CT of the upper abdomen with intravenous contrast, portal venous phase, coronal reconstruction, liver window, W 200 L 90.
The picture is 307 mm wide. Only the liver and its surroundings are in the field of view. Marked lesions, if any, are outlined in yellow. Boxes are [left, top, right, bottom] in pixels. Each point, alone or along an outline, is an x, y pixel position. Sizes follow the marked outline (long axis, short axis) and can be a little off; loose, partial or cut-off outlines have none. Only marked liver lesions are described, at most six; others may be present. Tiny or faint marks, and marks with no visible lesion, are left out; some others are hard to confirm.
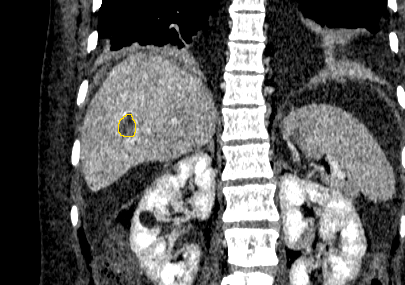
This plane shows an oval hypoattenuating, poorly enhancing lesion in the right liver lobe, about 16 x 12 mm. Its attenuation is about 60 HU; the adjacent liver is about 115 HU. Its margin is well defined.